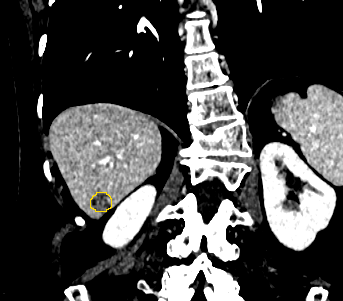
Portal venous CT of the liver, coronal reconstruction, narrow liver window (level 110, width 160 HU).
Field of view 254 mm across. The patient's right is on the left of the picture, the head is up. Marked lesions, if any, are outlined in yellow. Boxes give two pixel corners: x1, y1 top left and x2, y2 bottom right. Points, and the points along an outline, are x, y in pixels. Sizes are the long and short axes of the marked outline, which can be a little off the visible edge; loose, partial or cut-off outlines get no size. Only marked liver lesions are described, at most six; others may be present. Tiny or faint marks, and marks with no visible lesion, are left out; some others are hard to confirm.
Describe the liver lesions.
There is a round hypoattenuating focal lesion in the right hepatic lobe, measuring about 15 by 14 mm.
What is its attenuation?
Its attenuation is about 80 HU; the adjacent liver is about 130 HU.